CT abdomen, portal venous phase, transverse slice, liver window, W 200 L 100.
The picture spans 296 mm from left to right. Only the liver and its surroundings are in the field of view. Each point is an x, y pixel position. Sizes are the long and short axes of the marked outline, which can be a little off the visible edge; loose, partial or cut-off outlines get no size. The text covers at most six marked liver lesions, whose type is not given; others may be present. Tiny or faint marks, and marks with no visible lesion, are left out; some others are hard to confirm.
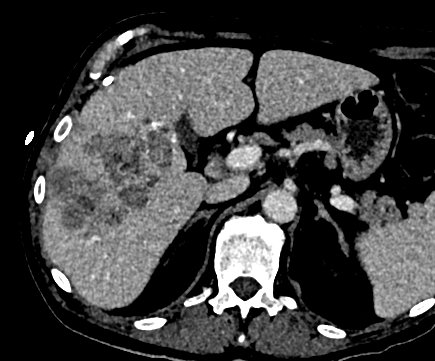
Hypoattenuating lesion mainly in the right lobe, about 100 x 60 mm. It is hypoattenuating to the liver parenchyma by about 30 HU (80 versus 110 HU). It shows heterogeneous contrast enhancement, from about 50 to 115 HU.